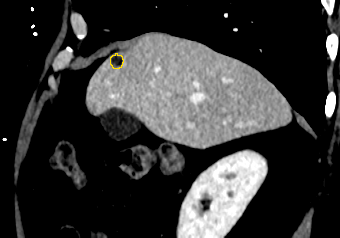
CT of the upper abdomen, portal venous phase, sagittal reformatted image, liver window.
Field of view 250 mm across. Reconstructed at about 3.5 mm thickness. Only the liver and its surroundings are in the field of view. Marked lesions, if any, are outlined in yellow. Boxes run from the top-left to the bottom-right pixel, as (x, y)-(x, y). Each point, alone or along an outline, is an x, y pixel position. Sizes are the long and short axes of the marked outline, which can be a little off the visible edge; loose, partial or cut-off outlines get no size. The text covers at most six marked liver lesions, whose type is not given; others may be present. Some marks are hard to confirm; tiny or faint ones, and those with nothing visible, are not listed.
There is a round hypoattenuating lesion in the liver, measuring about 10 by 9 mm. It measures about 15 HU against about 105 HU in the liver around it. Its margin is well defined.